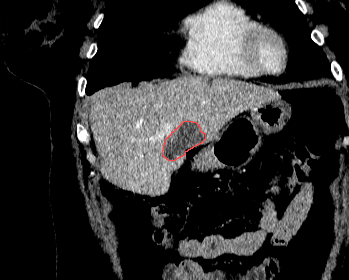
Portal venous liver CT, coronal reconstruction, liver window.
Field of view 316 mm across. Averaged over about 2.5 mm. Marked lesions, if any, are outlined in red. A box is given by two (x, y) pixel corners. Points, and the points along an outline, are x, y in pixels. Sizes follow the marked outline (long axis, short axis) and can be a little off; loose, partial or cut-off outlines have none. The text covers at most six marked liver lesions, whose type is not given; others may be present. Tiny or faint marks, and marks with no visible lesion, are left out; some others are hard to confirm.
- Findings: This plane shows a hypoattenuating, poorly enhancing lesion in the left lobe, about 42 by 23 mm.
- Appearance: Its attenuation is about 35 HU; the adjacent liver is about 80 HU.
- Impression: Hypoattenuating, poorly enhancing lesion in the left lobe, 4.2 cm on this plane.